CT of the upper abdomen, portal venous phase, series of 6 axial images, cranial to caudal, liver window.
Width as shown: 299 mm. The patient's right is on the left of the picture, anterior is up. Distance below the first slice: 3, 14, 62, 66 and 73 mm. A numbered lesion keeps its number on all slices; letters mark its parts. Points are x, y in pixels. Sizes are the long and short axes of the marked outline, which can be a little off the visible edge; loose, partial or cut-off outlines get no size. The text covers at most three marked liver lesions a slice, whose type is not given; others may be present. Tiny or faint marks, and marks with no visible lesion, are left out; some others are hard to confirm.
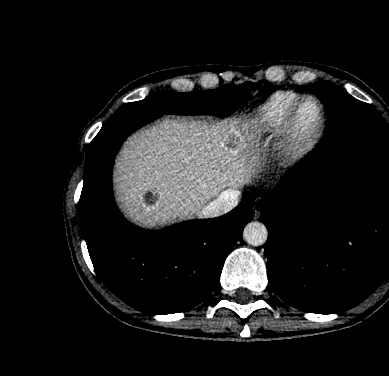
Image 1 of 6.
This slice shows two marked liver lesions. (1) Rounded hypoattenuating, poorly enhancing lesion, 1.2 x 1.1 cm, in the right hepatic lobe, at (150, 198). (2) Hypoattenuating focal lesion, in the left hepatic lobe, at (234, 141). Lesion 1's attenuation is about 45 HU; the adjacent liver is about 110 HU. It is well circumscribed.
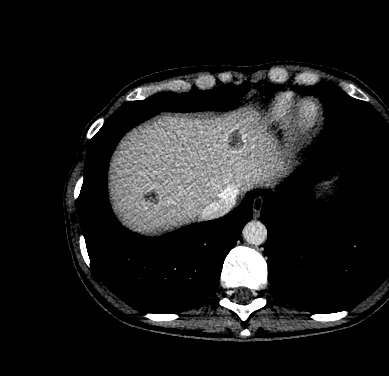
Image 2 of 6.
Two marked liver lesions are seen on this slice. (2) Hypoattenuating, poorly enhancing lesion, 1.4 x 1.2 cm, in the left hepatic lobe, at (235, 141). (1) 1.1 x 0.9 cm hypoattenuating, poorly enhancing focal lesion in the right hepatic lobe, at (151, 197). Lesion 2 is hypoattenuating to the liver parenchyma by about 50 HU (60 versus 110 HU).
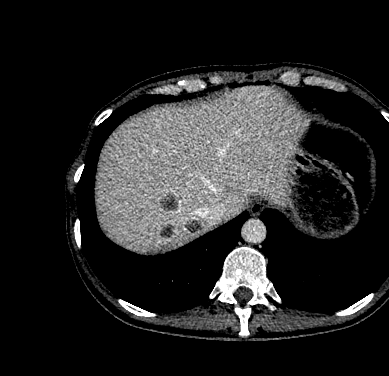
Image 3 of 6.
This slice shows three marked liver lesions. (3) 1.3 x 1.2 cm rounded poorly enhancing, hypoattenuating lesion in the right liver lobe, at (169, 202). (4) 1.2 x 1.0 cm poorly enhancing, hypoattenuating lesion in the liver, at (193, 226). (5) Hypoattenuating lesion, 1.1 x 0.9 cm, in the right lobe, at (167, 231). Lesion 3 is hypoattenuating to the liver parenchyma by about 60 HU (50 versus 110 HU).
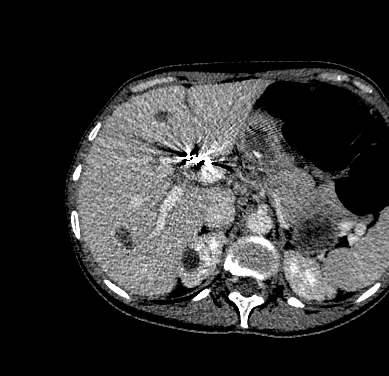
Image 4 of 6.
This slice shows at least two marked liver lesions. (6) 1.8 x 1.2 cm ovoid hypoattenuating, poorly enhancing lesion in the right lobe, posteriorly, at (123, 236). (7) Poorly enhancing, hypoattenuating focal lesion, 1.0 x 1.0 cm, in the liver, at (161, 116). Lesion 6 is hypoattenuating to the liver parenchyma by about 50 HU (50 versus 100 HU).
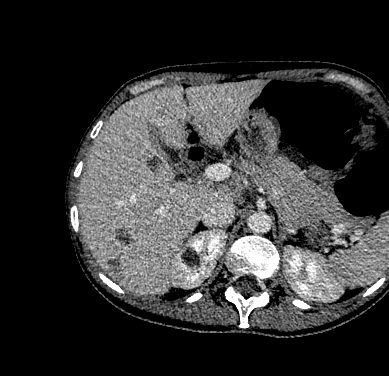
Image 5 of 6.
At least three marked liver lesions are seen on this slice. (6) Oval hypoattenuating, poorly enhancing lesion, 1.4 x 1.0 cm, in the right lobe, toward the back, at (122, 235). (8) 1.2 x 1.2 cm round hypoattenuating, poorly enhancing focal lesion in the right lobe, at (154, 164). (9) 1.1 x 1.0 cm hypoattenuating lesion in the right liver lobe, toward the back, at (114, 265). Lesion 6 is hypoattenuating to the liver parenchyma by about 50 HU (55 versus 105 HU).
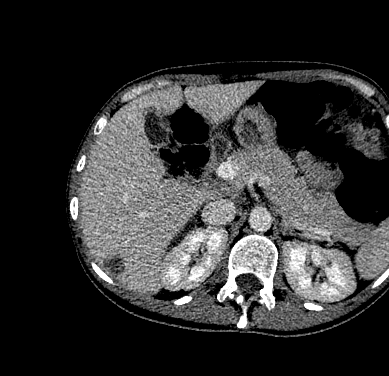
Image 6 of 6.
(9) There is a poorly enhancing, hypoattenuating lesion in the right hepatic lobe, toward the back, measuring about 1.7 x 1.5 cm. Its attenuation is about 45 HU; the adjacent liver is about 100 HU.
Impression: These slices show nine marked liver lesions in both lobes. The largest by volume spans 17 mm transverse, 15 mm anteroposterior and 17 mm craniocaudal, volume about 2.4 mL.